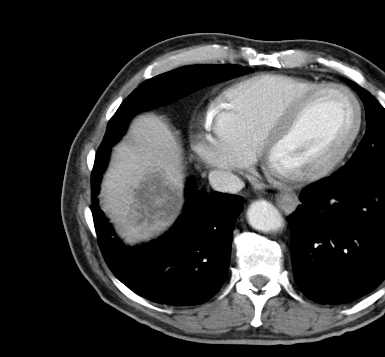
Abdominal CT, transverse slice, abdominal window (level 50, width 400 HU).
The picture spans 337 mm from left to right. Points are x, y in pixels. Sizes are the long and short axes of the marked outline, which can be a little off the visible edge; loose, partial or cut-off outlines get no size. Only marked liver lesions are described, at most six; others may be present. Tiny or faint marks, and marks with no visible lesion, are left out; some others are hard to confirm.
Description: A hypoattenuating mass lesion is seen in the right hepatic lobe, subcapsular; it measures about 53 by 44 mm on this slice. It is hypoattenuating to the liver parenchyma by about 55 HU (40 versus 95 HU).
Impression: Hypoattenuating mass lesion, 5.3 cm, in the right hepatic lobe.